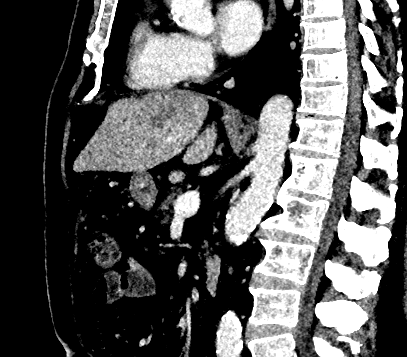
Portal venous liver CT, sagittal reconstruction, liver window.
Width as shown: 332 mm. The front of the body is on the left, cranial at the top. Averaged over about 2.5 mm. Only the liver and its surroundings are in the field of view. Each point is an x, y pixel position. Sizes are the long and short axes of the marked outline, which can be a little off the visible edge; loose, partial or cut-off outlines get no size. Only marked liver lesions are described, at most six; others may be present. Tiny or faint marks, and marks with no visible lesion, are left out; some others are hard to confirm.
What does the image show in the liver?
This plane shows a mildly hypoattenuating mass in the left hepatic lobe.
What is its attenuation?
It measures about 75 HU against about 85 HU in the liver around it.
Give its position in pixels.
Location on the image: (154, 110).